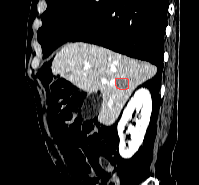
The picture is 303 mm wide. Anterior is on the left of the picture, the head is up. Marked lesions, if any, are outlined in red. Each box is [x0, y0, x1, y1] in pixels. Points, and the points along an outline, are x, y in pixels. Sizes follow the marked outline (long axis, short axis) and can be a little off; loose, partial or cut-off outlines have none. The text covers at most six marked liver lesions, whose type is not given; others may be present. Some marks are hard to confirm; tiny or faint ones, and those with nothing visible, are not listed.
CT of the upper abdomen, portal venous phase, sagittal reformatted image, liver window.
- Findings: Hypoattenuating lesion in the right hepatic lobe, about 21 by 17 mm.
- Appearance: It is hypoattenuating to the liver parenchyma by about 30 HU (80 versus 110 HU).
- Impression: Hypoattenuating lesion in the right hepatic lobe, up to 2.1 cm here.